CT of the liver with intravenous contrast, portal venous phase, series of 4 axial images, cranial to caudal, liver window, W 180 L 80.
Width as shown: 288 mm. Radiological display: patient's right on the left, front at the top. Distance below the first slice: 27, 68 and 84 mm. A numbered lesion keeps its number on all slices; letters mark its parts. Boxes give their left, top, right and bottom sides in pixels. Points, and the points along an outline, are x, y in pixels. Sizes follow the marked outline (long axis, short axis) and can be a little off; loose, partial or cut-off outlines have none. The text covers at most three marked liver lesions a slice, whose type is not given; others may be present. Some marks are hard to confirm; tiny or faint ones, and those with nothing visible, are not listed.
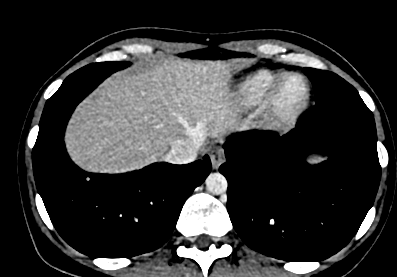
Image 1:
No focal liver lesion is marked on this slice. Liver attenuation is about 100 HU.
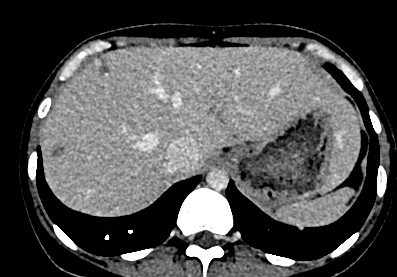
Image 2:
This slice shows two marked liver lesions. (1) 1.0 x 0.8 cm hypoattenuating focal lesion in the right liver lobe, within left=51, top=146, right=63, bottom=156. (2) Hypoattenuating, poorly enhancing lesion, 1.0 x 0.6 cm, in the liver, within left=100, top=60, right=109, bottom=72. Lesion 1 measures about 65 HU against about 95 HU in the liver around it.
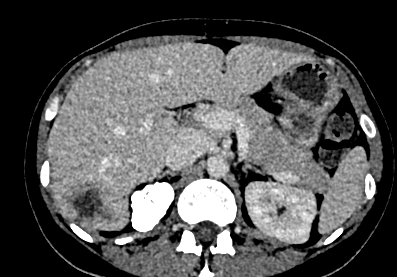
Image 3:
(3) There is a hypoattenuating lesion in the right liver lobe, toward the back. Its attenuation is about 55 HU; the adjacent liver is about 95 HU. It is partially enhancing, ranging from about 20 to 90 HU. Position: (90, 201).
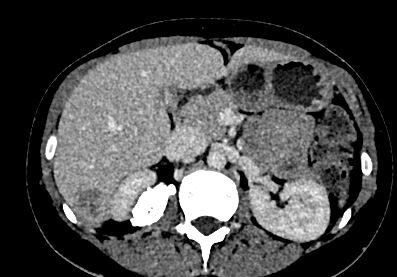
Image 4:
(3) This slice shows a hypoattenuating lesion in the right hepatic lobe, posteriorly, about 2.4 x 2.0 cm. It is hypoattenuating to the liver parenchyma by about 25 HU (70 versus 95 HU). Its bounding box is left=75, top=188, right=105, bottom=217.
Conclusion: Three marked liver lesions are seen on these slices.